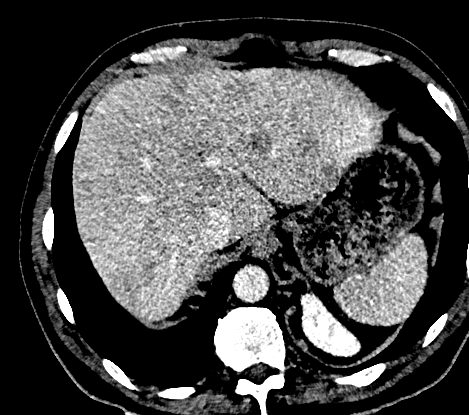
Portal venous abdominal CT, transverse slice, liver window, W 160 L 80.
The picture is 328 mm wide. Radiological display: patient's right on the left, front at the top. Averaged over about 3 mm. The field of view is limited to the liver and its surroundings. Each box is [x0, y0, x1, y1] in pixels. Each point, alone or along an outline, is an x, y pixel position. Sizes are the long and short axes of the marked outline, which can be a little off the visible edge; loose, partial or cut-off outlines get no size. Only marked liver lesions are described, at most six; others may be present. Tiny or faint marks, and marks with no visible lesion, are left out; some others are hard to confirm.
FINDINGS: At least four marked liver lesions are seen on this slice. (1) Hypoattenuating lesion in the left lobe, at (238, 91). (2) Round hypoattenuating lesion, 14 by 14 mm, in the left liver lobe, outline 253,134 262,134 268,137 269,145 264,151 258,151 252,147 250,142. (3) Faintly hypoattenuating lesion in the liver, at (209, 181). This slice passes near its upper end. (4) Hypoattenuating focal lesion, in the left lobe, at (327, 172). Lesion 1 measures about 90 HU against about 110 HU in the liver around it.
IMPRESSION: Multiple liver lesions. All are hypoattenuating to the liver.